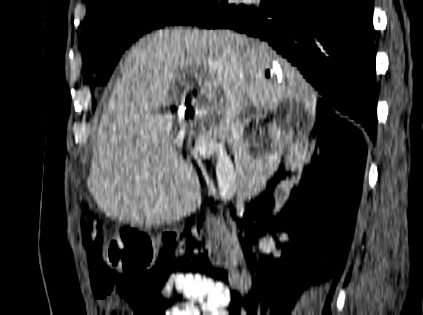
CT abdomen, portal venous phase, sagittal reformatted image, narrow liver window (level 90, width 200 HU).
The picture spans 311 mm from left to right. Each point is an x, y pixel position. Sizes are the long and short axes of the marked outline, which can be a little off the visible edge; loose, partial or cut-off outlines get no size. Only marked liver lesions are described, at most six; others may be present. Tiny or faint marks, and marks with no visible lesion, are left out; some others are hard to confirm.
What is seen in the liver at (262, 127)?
Hypoattenuating mass lesion mainly in the right lobe. This plane passes near its edge. It measures about 55 HU against about 110 HU in the liver around it. It is partially enhancing, ranging from about 25 to 100 HU. It could be a cluster of lesions or two adjacent lesions that have merged.
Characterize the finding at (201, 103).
Hypoattenuating lesion in the liver. It measures about 75 HU against about 110 HU in the liver around it. It is heterogeneous. A markedly hyperattenuating focus of over 300 HU lies within it.